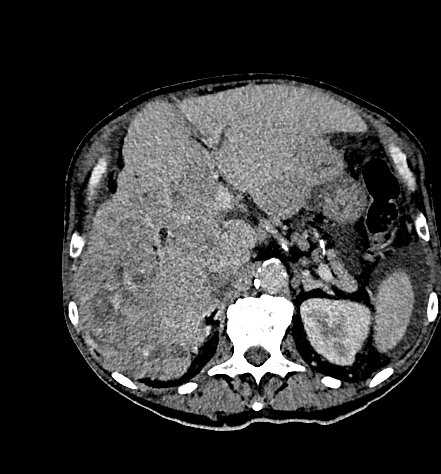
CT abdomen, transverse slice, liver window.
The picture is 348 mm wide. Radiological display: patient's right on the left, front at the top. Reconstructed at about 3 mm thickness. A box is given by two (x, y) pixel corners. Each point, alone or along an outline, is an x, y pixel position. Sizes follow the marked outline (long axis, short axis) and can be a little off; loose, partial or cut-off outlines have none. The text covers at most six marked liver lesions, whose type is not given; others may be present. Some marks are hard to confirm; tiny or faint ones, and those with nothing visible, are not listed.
Description: There are at least five marked areas on this slice; they are parts of at least three liver lesions. (1a) Slightly hypoattenuating part, in the right hepatic lobe, at (128, 256). (1b) Mildly hypoattenuating part in the right lobe, toward the back, at (107, 327). (1c) Heterogeneous part in the right hepatic lobe, posteriorly, at (156, 355). (2) Hypoattenuating lesion in the liver, at (219, 283). (3) Hypoattenuating lesion, in the left lobe, at (323, 165). It is larger on the slices above. Part 1a measures about 55 HU against about 65 HU in the liver around it.
Summary: Multiple liver lesions in both lobes.